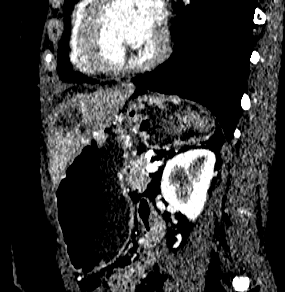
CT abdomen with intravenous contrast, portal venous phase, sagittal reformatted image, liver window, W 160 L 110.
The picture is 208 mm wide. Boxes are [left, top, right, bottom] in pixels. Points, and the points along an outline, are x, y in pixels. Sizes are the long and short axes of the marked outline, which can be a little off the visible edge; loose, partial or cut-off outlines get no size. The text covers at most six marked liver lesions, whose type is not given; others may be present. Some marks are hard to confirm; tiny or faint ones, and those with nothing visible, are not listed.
Description: A hypoattenuating lesion is seen in the left lobe; it measures about 28 by 21 mm on this plane. It is hypoattenuating to the liver parenchyma by about 40 HU (70 versus 110 HU). It lies within [54, 99, 86, 133].
Impression: Hypoattenuating lesion, 2.8 cm, in the left lobe.